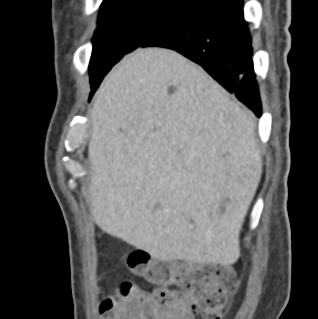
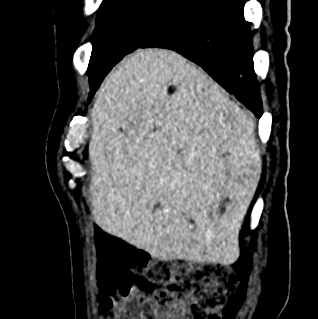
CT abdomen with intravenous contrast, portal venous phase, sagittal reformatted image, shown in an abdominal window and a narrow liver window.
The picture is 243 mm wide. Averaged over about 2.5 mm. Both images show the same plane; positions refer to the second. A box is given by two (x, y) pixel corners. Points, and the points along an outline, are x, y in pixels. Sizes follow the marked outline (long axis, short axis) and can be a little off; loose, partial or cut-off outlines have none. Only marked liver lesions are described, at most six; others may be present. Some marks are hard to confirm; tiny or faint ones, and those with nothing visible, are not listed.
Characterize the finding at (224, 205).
Poorly enhancing, hypoattenuating lesion in the right lobe, posteriorly. It measures about 55 HU against about 100 HU in the liver around it.
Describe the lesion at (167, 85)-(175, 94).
Hypoattenuating lesion in the right liver lobe, about 0.8 cm.